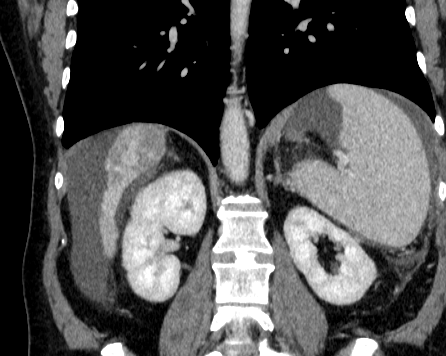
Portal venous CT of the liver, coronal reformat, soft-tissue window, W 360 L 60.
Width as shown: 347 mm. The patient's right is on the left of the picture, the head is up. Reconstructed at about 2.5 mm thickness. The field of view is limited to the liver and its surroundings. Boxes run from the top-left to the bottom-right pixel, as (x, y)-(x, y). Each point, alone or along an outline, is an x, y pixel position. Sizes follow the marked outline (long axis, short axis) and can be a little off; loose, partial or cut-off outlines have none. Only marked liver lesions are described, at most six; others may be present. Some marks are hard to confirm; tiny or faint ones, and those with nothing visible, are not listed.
A mass lesion is seen in the right hepatic lobe. It shows heterogeneous contrast enhancement, from about 60 to 130 HU. It could be a cluster of lesions or two adjacent lesions that have merged. Location on the image: (134, 155).